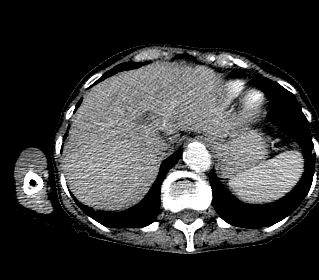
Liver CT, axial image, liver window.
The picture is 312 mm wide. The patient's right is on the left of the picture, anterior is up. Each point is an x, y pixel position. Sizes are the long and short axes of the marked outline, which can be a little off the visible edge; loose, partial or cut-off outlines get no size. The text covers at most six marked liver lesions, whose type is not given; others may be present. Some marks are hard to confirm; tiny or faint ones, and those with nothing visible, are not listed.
Description: There is a hypoattenuating lesion in the liver. It is hypoattenuating to the liver parenchyma by about 20 HU (50 versus 70 HU). It lies at (147, 119).
Conclusion: Hypoattenuating lesion in the liver.